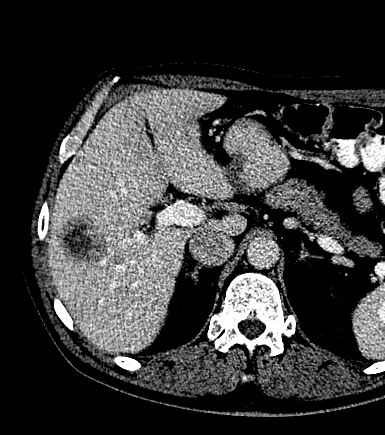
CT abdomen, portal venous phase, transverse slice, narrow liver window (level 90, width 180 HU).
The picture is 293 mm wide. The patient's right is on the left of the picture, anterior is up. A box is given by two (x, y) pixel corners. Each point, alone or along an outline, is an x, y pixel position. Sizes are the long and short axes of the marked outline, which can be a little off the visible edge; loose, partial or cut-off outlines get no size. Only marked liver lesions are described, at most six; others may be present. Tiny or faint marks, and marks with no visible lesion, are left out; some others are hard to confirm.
FINDINGS: A hypoattenuating lesion is seen in the right hepatic lobe; it measures about 39 by 32 mm on this slice. Its attenuation is about 60 HU; the adjacent liver is about 110 HU. It enhances only in part, measuring from about 20 to 95 HU. Location on the image: (59, 215)-(105, 262).
IMPRESSION: Hypoattenuating lesion in the right hepatic lobe, 3.9 cm on this slice.